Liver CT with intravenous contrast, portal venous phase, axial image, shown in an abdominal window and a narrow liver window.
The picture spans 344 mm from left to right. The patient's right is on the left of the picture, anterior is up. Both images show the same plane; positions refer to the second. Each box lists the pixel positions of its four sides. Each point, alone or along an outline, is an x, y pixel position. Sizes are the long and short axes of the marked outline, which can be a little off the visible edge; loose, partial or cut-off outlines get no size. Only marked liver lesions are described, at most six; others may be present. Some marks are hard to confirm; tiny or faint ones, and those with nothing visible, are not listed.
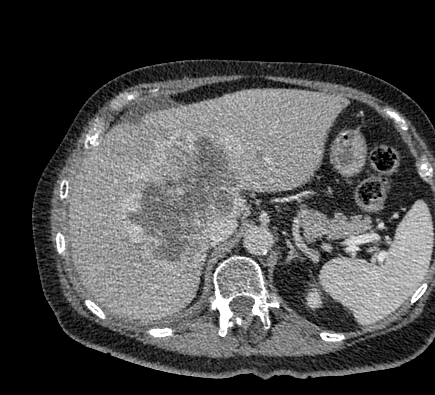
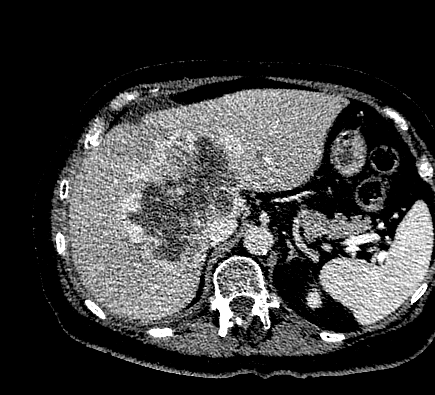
On this image: There is a hypoattenuating mass in the liver, measuring about 104 x 80 mm. It is hypoattenuating to the liver parenchyma by about 45 HU (50 versus 95 HU). It is partially enhancing, ranging from about 10 to 115 HU. Its bounding box is left=123, top=136, right=238, bottom=264.
IMPRESSION: Hypoattenuating mass in the liver, up to 10.4 cm here.